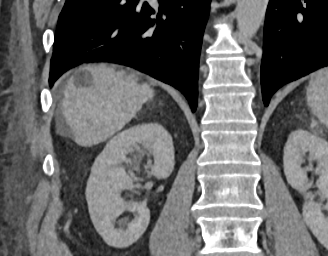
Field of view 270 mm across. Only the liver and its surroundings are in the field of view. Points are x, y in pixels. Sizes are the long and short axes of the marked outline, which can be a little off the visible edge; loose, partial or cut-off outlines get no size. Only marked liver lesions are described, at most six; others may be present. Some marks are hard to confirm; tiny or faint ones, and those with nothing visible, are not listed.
CT of the liver, coronal reformat, abdominal window (level 40, width 400 HU).
Rounded hypoattenuating focal lesion in the right liver lobe, about 18 by 16 mm. It is hypoattenuating to the liver parenchyma by about 65 HU (0 versus 65 HU). Its margin is well defined.